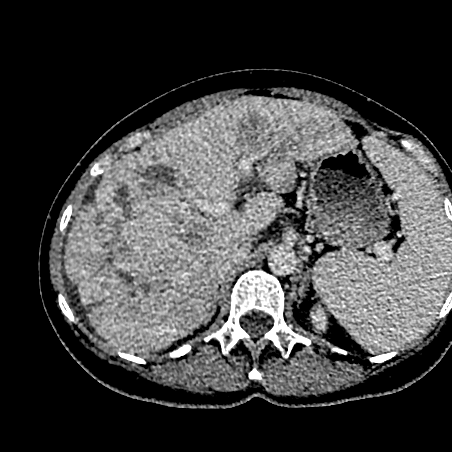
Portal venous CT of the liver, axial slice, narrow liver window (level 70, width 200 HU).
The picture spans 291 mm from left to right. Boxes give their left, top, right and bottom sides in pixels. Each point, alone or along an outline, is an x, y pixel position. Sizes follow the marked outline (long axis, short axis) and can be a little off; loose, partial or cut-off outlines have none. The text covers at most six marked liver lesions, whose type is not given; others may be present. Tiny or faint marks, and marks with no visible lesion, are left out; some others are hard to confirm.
This slice shows five marked areas, which belong to four liver lesions. (1a) Large hypoattenuating part, mostly in the right hepatic lobe, at (155, 179). (2) Hypoattenuating lesion, in the left liver lobe, at (255, 132). (1b) Hypoattenuating part, in the liver, at (193, 235). (3) Poorly enhancing, hypoattenuating lesion in the right liver lobe, at (147, 288). This slice passes near its upper end. (4) Hypoattenuating focal lesion, 12 x 8 mm, in the right hepatic lobe, within left=117, top=270, right=134, bottom=284. Part 1a's attenuation is about 65 HU; the adjacent liver is about 95 HU. It is partially enhancing, ranging from about 25 to 100 HU. It could be a cluster of lesions or two adjacent lesions that have merged.